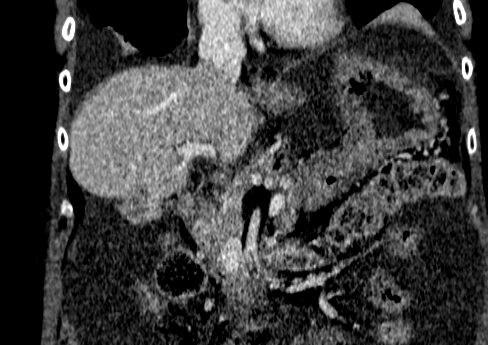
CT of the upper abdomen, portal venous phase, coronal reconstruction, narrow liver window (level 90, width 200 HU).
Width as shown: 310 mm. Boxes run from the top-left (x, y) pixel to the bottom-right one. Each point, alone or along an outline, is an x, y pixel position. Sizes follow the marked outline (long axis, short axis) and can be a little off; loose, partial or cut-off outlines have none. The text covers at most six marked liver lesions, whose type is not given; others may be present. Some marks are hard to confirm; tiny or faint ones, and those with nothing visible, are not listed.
Findings: A hypoattenuating lesion is seen in the right lobe. It measures about 70 HU against about 100 HU in the liver around it. It lies at (138, 207).
IMPRESSION: Hypoattenuating lesion in the right lobe.